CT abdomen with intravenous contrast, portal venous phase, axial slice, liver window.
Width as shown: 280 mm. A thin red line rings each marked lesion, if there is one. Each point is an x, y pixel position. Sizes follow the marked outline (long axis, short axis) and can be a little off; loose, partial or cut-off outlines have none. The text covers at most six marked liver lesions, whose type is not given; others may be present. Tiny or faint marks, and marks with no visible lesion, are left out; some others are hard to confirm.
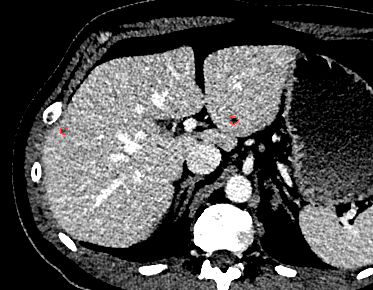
FINDINGS: Two marked liver lesions are seen on this slice. (1) Hypoattenuating focal lesion, 6 mm, in the liver, at (233, 120). (2) Hypoattenuating lesion, 5 mm, in the right liver lobe, at (63, 130). Both are too small to characterize.
Conclusion: Multiple liver lesions, up to 6 mm here.